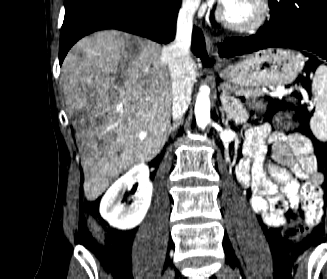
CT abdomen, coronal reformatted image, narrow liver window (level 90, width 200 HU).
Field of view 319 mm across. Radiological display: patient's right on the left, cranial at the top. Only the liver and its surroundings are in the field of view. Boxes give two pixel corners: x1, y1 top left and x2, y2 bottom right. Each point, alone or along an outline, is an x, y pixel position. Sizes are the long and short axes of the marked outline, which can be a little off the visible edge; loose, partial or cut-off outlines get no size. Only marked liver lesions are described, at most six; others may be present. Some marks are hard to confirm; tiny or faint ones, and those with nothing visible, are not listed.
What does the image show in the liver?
One marked liver lesion appears as at least three separate parts on this plane. (1a) Large hypoattenuating part in the right hepatic lobe, at (87, 122). (1b) Lobulated hypoattenuating part, in the right liver lobe, at (131, 48). (1c) Hypoattenuating part, in the right liver lobe, at (113, 96).
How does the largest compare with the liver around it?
Part 1a's attenuation is about 85 HU; the adjacent liver is about 105 HU. It may consist of adjoining lesions.